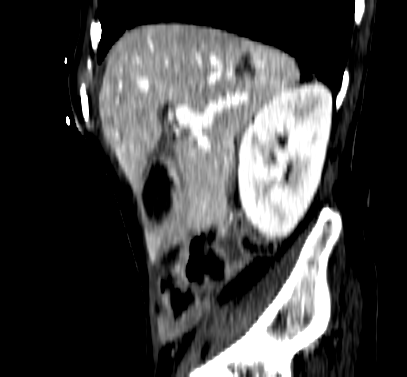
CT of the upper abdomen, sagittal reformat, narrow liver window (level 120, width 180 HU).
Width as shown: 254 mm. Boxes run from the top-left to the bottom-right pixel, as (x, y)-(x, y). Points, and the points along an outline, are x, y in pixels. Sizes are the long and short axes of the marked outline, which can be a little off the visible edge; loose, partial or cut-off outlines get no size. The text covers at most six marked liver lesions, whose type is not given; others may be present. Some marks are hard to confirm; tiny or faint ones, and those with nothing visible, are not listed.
FINDINGS: There is a hypoattenuating lesion in the right lobe, measuring about 1.6 x 1.3 cm. It is hypoattenuating to the liver parenchyma by about 65 HU (75 versus 140 HU). Its margin is well defined. Its outline runs through (241, 56) (250, 56) (250, 59) (254, 64) (255, 71) (254, 75) (251, 76) (251, 79) (238, 79) (238, 76) (235, 75) (235, 64) (238, 63).
Summary: Hypoattenuating lesion, 1.6 cm, in the right lobe.